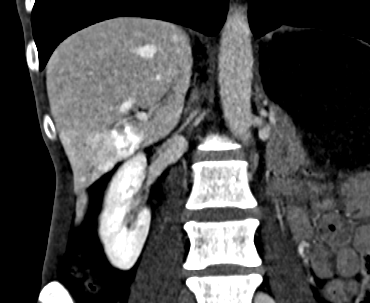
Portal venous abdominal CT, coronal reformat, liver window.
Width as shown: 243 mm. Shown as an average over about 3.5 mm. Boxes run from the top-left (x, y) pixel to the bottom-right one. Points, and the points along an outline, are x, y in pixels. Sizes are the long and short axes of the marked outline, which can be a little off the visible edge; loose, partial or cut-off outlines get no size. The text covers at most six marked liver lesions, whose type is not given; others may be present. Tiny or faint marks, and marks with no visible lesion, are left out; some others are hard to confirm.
Hyperattenuating lesion in the right lobe. Position: (118, 143).